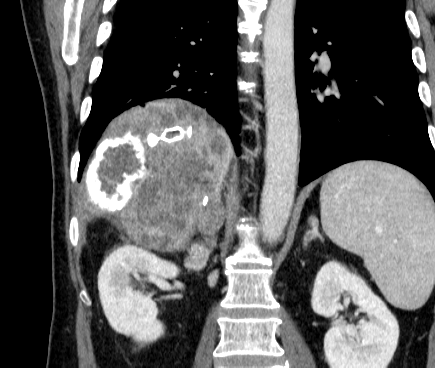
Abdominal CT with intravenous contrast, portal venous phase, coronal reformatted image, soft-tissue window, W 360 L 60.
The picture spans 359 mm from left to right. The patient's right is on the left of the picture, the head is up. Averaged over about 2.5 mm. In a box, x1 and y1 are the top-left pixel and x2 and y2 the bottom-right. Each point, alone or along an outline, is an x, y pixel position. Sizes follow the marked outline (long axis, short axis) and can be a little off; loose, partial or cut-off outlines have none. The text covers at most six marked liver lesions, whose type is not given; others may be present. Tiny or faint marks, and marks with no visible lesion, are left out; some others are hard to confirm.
Findings: Large heterogeneous lesion mainly in the right lobe. A markedly hyperattenuating focus of over 500 HU lies within it at (93, 184). Position: (152, 168).
IMPRESSION: Large heterogeneous lesion mainly in the right lobe.